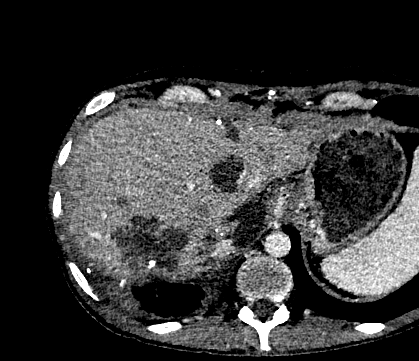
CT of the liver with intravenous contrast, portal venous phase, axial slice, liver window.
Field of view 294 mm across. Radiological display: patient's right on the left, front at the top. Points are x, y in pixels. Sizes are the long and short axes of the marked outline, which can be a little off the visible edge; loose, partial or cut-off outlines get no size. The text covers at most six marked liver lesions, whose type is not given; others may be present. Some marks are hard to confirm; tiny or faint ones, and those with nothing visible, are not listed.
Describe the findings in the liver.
There are six marked areas on this slice; they are parts of four liver lesions. (1a) 55 by 39 mm hypoattenuating part in the right hepatic lobe, toward the back, at (143, 241). (1b) 30 by 24 mm hypoattenuating part in the liver, at (224, 176). (2) Hypoattenuating lesion in the left lobe, at (232, 133). (3) Hypoattenuating focal lesion, in the liver, at (210, 239). (4) Hypoattenuating lesion in the right hepatic lobe, at (122, 201). It is larger on the slices below. (1c) 7 by 5 mm hypoattenuating part in the right lobe, at (202, 210).
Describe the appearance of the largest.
Part 1a is hypoattenuating to the liver parenchyma by about 50 HU (40 versus 90 HU). A markedly hyperattenuating focus of over 500 HU lies within it.